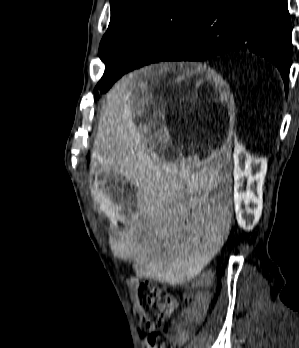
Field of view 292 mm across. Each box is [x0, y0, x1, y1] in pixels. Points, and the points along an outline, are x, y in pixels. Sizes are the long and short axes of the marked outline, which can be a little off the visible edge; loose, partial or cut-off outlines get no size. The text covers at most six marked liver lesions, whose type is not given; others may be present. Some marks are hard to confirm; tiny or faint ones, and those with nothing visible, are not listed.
CT of the upper abdomen with intravenous contrast, portal venous phase, sagittal reformat, narrow liver window (level 90, width 180 HU).
- Findings: This plane shows three marked liver lesions. (1) 110 x 102 mm rounded hypoattenuating mass in the right hepatic lobe, subcapsular, within [128, 61, 230, 163]. (2) 55 x 29 mm hypoattenuating mass lesion in the right liver lobe, within [97, 172, 137, 218]. (3) Mildly hypoattenuating focal lesion, in the right lobe, at (217, 196).
- Appearance: Lesion 1 is hypoattenuating to the liver parenchyma by about 55 HU (40 versus 95 HU). It is partially enhancing, ranging from about 15 to 80 HU.
- Impression: Multiple liver lesions in the right lobe, up to 11.0 cm here. All are hypoattenuating to the liver.